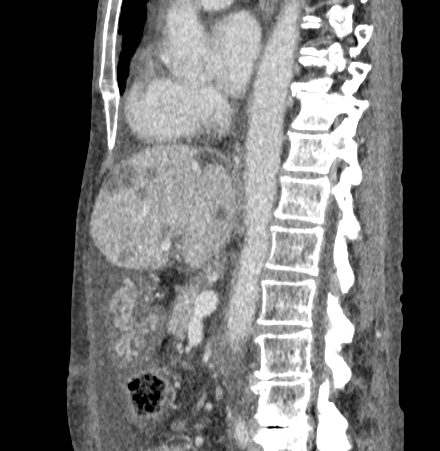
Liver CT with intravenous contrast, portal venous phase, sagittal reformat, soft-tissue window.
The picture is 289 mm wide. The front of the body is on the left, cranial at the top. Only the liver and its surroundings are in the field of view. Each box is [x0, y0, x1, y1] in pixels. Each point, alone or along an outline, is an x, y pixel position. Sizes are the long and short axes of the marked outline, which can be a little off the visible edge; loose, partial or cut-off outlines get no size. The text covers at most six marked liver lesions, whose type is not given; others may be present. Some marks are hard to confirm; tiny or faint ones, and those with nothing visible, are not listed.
Findings: This plane shows five marked areas, which belong to four liver lesions. (1a) 25 by 17 mm poorly enhancing, hypoattenuating part in the left liver lobe, within [103, 165, 138, 194]. (2) Hypoattenuating lesion in the left lobe, at (125, 255). Only its margin lies in this plane. (3) 10 by 9 mm round poorly enhancing, hypoattenuating lesion in the liver, within [214, 207, 226, 220]. (1b) 9 by 7 mm hypoattenuating part in the left lobe, within [137, 187, 146, 199]. (4) 8 mm hypoattenuating focal lesion in the left liver lobe, within [146, 168, 156, 179]. Lesion 4 is too small to characterize. Part 1a's attenuation is about 60 HU; the adjacent liver is about 115 HU. Its margin is well defined.
Conclusion: Multiple liver lesions, up to 2.5 cm here. All are hypoattenuating to the liver.